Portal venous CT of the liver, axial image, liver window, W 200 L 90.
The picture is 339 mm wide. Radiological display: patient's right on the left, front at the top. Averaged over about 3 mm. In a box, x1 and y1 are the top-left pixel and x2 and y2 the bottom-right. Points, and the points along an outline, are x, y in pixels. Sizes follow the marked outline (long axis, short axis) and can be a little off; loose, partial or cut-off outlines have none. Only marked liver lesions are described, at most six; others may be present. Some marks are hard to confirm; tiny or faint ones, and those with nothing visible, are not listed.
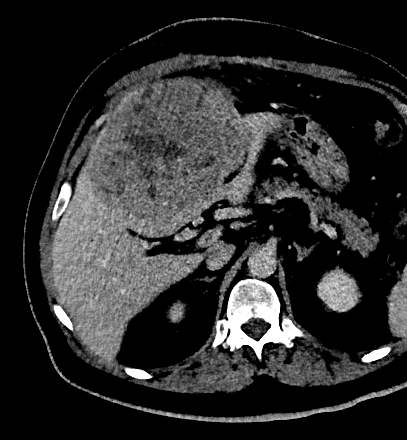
FINDINGS: Hypoattenuating lesion in the liver, about 133 x 103 mm. It measures about 65 HU against about 90 HU in the liver around it. Outline: 173,80 204,87 220,97 245,142 233,165 219,175 210,197 197,197 154,219 139,217 122,210 112,198 105,200 92,182 89,170 104,155 106,135 123,108 145,90.
Conclusion: Hypoattenuating lesion in the liver, 13.3 cm on this slice.